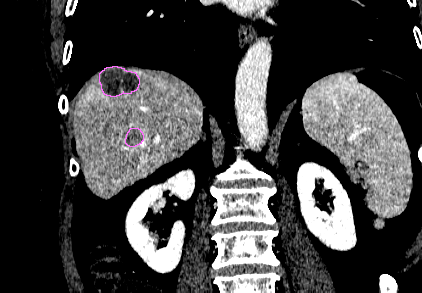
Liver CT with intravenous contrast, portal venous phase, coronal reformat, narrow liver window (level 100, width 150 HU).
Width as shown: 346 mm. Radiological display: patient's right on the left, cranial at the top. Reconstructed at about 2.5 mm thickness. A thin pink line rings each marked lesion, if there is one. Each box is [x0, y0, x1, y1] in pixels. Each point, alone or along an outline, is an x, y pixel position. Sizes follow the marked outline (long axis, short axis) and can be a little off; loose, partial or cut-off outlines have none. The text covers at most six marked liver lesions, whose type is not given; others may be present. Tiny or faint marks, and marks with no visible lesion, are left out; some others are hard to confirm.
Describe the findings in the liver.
Two focal liver lesions are marked on this plane. (1) Hypoattenuating, poorly enhancing lesion, 32 by 24 mm, in the liver, abutting the liver capsule, at (114, 81). (2) 15 by 13 mm round hypoattenuating lesion in the liver, at (134, 137).
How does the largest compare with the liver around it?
Lesion 1 is hypoattenuating to the liver parenchyma by about 55 HU (55 versus 110 HU).